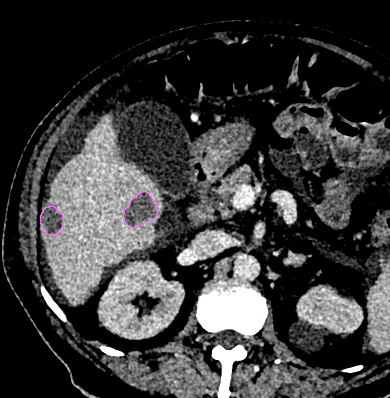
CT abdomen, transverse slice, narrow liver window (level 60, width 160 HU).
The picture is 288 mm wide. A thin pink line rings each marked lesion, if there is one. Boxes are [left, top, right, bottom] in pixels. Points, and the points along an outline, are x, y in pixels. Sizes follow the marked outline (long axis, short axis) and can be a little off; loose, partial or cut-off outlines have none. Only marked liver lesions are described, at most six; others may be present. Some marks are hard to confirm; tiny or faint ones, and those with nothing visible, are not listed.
This slice shows two marked liver lesions. (1) Hypoattenuating lesion, 27 x 21 mm, mostly in the right hepatic lobe, at (141, 209). (2) 20 x 16 mm hypoattenuating lesion in the right lobe, at (51, 219). Lesion 1 measures about 40 HU against about 85 HU in the liver around it.